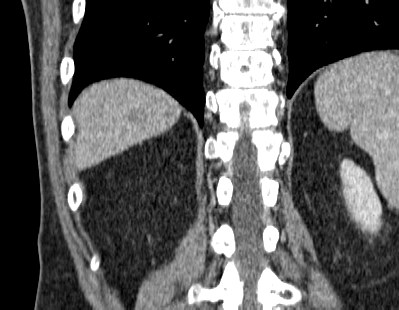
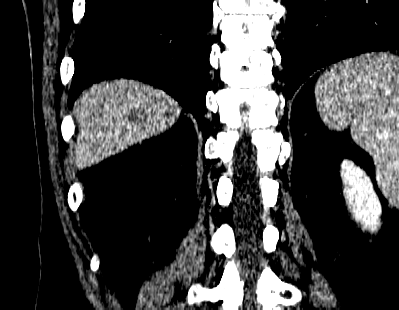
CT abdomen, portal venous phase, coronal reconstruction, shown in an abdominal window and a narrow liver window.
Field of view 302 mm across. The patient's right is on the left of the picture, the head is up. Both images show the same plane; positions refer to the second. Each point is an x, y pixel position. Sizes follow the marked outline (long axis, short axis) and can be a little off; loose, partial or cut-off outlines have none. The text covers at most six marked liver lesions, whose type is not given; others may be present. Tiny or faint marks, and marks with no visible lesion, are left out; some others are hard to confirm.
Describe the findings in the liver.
Ovoid poorly enhancing, hypoattenuating focal lesion in the right liver lobe, about 15 x 11 mm.
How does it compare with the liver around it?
Its attenuation is about 60 HU; the adjacent liver is about 95 HU.